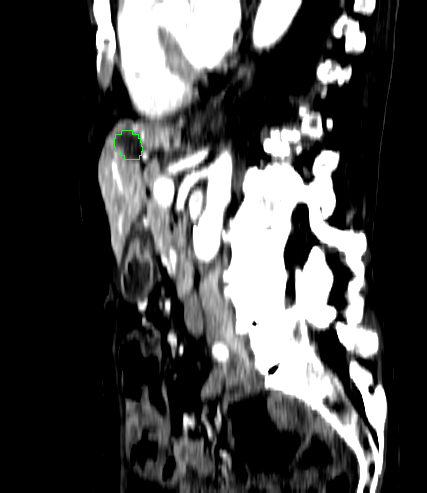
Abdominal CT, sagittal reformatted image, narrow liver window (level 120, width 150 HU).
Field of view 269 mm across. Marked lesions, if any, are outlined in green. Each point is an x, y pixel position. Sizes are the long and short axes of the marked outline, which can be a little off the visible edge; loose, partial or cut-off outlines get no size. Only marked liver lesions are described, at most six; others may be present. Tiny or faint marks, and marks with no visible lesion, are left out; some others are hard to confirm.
Description: There is a hypoattenuating focal lesion in the left lobe, measuring about 20 by 16 mm. Its attenuation is about 65 HU; the adjacent liver is about 130 HU. It is well defined.
Conclusion: Hypoattenuating focal lesion in the left lobe, up to 2.0 cm here.